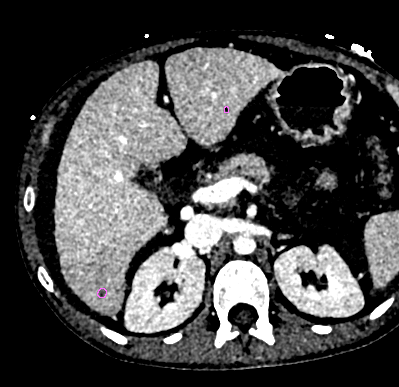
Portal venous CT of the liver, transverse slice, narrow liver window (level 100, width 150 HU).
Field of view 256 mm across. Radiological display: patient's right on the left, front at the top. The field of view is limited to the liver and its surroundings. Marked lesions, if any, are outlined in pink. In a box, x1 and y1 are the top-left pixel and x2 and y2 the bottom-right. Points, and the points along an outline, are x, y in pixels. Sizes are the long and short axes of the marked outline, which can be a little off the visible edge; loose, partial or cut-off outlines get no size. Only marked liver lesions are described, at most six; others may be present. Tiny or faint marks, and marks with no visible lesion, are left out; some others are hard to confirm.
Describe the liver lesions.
This slice shows two marked liver lesions. (1) 5 mm hypoattenuating lesion in the right lobe, toward the back, at (102, 292). (2) 3 mm hypoattenuating focal lesion in the left liver lobe, at (226, 109). At this size, both are too small to characterize.